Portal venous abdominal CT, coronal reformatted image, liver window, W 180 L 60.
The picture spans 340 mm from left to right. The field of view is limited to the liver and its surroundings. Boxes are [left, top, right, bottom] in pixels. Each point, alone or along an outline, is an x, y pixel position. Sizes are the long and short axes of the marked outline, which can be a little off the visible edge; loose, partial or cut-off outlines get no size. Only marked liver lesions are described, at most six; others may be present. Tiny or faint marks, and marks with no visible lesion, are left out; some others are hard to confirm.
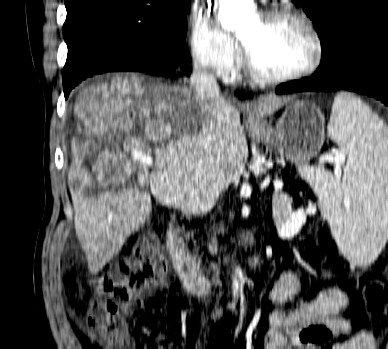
Description: This plane shows two marked areas that join into one lesion outside it. (1a) Large hypoattenuating part mostly in the right hepatic lobe, at (108, 133). (1b) Hypoattenuating part in the right hepatic lobe, at (145, 186). Part 1a is hypoattenuating to the liver parenchyma by about 25 HU (55 versus 80 HU). It could be a cluster of lesions or two adjacent lesions that have merged.